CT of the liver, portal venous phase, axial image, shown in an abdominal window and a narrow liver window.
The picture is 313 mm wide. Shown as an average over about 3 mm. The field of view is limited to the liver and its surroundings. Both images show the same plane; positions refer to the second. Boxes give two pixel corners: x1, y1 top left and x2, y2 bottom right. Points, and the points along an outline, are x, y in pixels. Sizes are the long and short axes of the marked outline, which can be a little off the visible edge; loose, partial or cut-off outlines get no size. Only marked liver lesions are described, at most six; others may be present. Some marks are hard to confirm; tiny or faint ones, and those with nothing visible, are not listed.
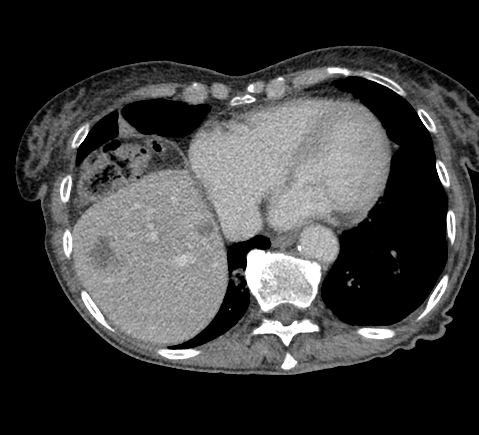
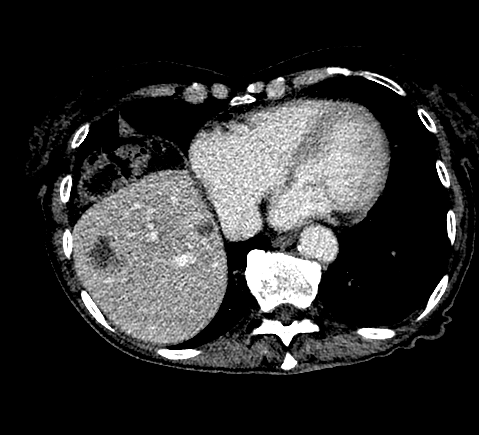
{"findings": "This slice shows two marked liver lesions. (1) Hypoattenuating, poorly enhancing lesion, 2.1 x 2.0 cm, in the right liver lobe, within x1=88 y1=237 x2=117 y2=268. (2) Poorly enhancing, hypoattenuating lesion in the right liver lobe, at (206, 228). It is larger on the slices above.", "appearance": "Lesion 1 measures about 45 HU against about 95 HU in the liver around it.", "impression": "Two liver lesions in the right lobe, the largest 2.1 cm on this slice."}